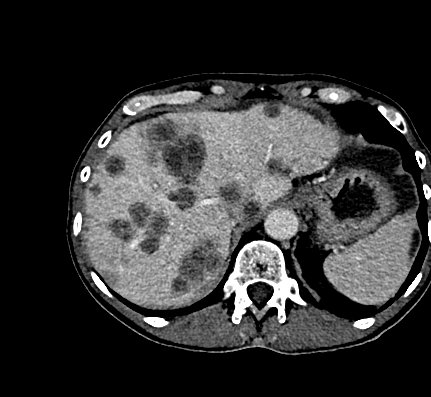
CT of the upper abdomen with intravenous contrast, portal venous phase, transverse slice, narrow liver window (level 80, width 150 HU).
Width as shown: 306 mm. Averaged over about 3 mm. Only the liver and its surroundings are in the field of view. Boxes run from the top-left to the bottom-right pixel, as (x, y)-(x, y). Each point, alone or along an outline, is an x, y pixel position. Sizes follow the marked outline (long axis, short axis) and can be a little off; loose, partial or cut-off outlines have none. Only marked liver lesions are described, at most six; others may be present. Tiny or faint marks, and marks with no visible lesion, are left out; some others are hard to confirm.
There are eight marked areas on this slice; they are parts of seven liver lesions. (1) Lobulated hypoattenuating, poorly enhancing mass in the liver, 6.6 x 4.2 cm overall, within (145, 119)-(205, 209). (2) Poorly enhancing, hypoattenuating lesion, 4.6 x 2.6 cm, mainly in the right lobe, within (172, 239)-(222, 293). (3a) Lobulated poorly enhancing, hypoattenuating part in the right liver lobe, at (154, 225). This slice passes near its upper end. (4) 3.4 x 1.6 cm hypoattenuating, poorly enhancing mass lesion in the liver, outline (229, 182) (236, 182) (243, 194) (258, 204) (259, 213) (256, 217) (252, 219) (243, 217) (236, 207) (221, 198) (219, 194) (219, 188). (5) 1.5 x 1.5 cm round hypoattenuating, poorly enhancing lesion in the right lobe, within (105, 155)-(124, 175). (6) 1.7 x 1.1 cm ovoid poorly enhancing, hypoattenuating focal lesion in the liver, within (267, 159)-(289, 175). Lesion 1 is hypoattenuating to the liver parenchyma by about 45 HU (50 versus 95 HU). Its outline is notched, as when neighboring lesions touch.